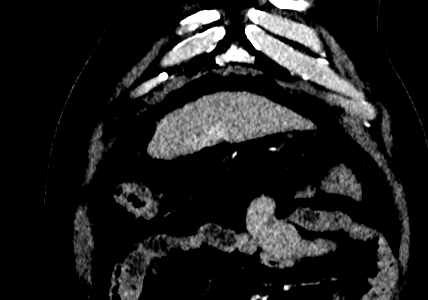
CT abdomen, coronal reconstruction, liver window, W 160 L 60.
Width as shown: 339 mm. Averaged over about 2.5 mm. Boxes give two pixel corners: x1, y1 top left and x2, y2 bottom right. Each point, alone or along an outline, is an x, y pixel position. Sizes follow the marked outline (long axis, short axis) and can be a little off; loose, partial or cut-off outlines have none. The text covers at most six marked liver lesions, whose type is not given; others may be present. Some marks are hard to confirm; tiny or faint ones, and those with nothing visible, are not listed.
Hyperattenuating lesion in the left hepatic lobe. It measures about 95 HU against about 70 HU in the liver around it. It lies at (211, 132).